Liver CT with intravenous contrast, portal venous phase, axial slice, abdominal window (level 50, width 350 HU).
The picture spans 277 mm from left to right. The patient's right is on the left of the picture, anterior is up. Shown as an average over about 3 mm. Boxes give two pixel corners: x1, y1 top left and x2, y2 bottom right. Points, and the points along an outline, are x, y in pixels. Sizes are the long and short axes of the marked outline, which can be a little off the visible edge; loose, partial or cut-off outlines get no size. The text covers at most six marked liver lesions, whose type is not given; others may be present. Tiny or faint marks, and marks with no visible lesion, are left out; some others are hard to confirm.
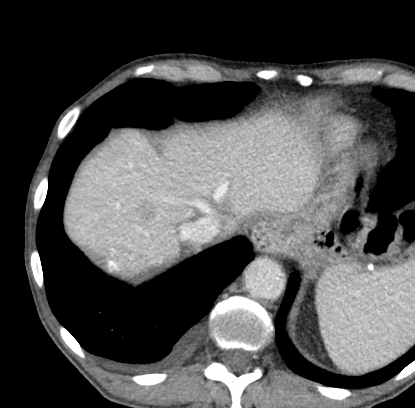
- Findings: A hypoattenuating focal lesion is seen in the liver.
- Position: (147, 210).
- Impression: Hypoattenuating focal lesion in the liver on this slice.